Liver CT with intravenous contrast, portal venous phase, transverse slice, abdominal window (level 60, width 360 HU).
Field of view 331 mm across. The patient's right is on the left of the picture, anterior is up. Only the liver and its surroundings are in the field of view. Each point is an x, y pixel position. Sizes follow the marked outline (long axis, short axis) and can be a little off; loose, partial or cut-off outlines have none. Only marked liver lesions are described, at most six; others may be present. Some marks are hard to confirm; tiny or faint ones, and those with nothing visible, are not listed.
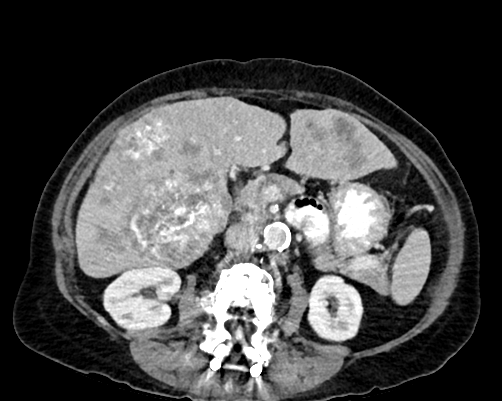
{"findings": "This slice shows seven marked areas, which belong to two liver lesions. (1a) Part with heterogeneous contrast enhancement, 73 x 53 mm, in the liver, subcapsular, at (174, 225). (1b) Part with heterogeneous enhancement, in the liver, at (134, 147). (2) Hypoattenuating lesion in the left hepatic lobe, 47 x 19 mm overall, at (344, 132). (1c) Oval hypoattenuating part, 19 x 12 mm, in the right liver lobe, at (105, 236). (1d) Oval hypoattenuating part, 13 x 10 mm, in the liver, at (188, 148). (1e) Hyperattenuating part, in the liver, at (158, 119).", "appearance": "Part 1a ranges from about 75 to 200 HU.", "impression": "Multiple liver lesions in both lobes, up to 7.3 cm here."}